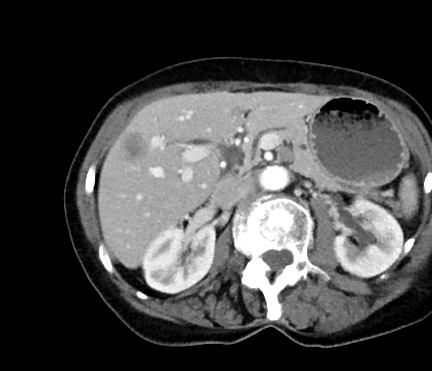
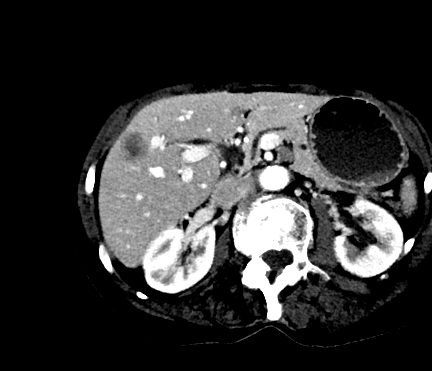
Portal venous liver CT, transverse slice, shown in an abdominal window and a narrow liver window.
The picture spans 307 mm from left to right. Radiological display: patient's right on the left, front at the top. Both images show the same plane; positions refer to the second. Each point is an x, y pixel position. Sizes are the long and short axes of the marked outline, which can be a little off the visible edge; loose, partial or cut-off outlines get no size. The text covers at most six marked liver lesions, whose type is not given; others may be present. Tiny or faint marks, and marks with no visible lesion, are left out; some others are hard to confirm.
{"findings": "Round hypoattenuating lesion in the right lobe, about 21 x 20 mm.", "appearance": "It is hypoattenuating to the liver parenchyma by about 45 HU (80 versus 125 HU).", "impression": "Round hypoattenuating lesion in the right lobe, up to 2.1 cm here."}